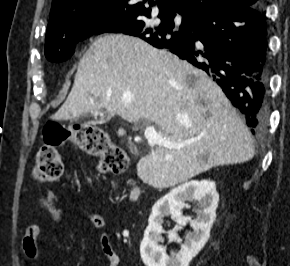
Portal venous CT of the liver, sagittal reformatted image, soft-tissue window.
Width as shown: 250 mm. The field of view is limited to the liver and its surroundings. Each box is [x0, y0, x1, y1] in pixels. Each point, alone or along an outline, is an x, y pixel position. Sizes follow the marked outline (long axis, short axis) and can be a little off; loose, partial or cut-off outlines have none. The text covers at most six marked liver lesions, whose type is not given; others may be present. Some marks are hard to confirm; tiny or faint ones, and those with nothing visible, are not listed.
There are at least five marked areas on this plane; they are parts of at least four liver lesions. (1) 1.4 x 1.3 cm round poorly enhancing, hypoattenuating lesion in the right liver lobe, within [185, 73, 198, 87]. (2a) 1.3 x 1.0 cm oval hypoattenuating part in the right hepatic lobe, toward the back, within [195, 95, 209, 107]. (3) Round poorly enhancing, hypoattenuating focal lesion, 1.2 x 1.0 cm, in the right hepatic lobe, toward the back, within [197, 149, 209, 162]. (2b) Hypoattenuating part, 0.8 cm, in the right hepatic lobe, posteriorly, within [202, 110, 211, 118]. (4) Hypoattenuating lesion, 0.6 cm, in the liver, within [95, 96, 101, 102]. At this size, lesion 4 is too small to characterize. Lesion 1 is hypoattenuating to the liver parenchyma by about 65 HU (45 versus 110 HU). It is well circumscribed.